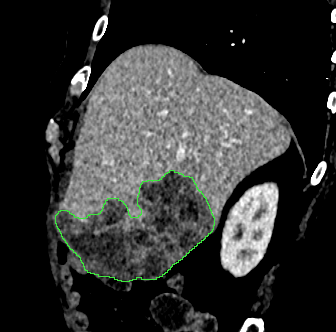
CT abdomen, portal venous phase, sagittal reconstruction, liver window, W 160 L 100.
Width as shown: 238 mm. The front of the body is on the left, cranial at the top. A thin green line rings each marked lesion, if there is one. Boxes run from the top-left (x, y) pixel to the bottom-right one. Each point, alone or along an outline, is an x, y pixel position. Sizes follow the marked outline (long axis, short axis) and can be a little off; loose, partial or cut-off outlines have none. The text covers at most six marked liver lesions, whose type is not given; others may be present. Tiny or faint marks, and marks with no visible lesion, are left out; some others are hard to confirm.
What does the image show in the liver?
There is a poorly enhancing, hypoattenuating lesion in the right liver lobe, subcapsular, measuring about 112 x 71 mm overall.
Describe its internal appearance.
It is hypoattenuating to the liver parenchyma by about 45 HU (60 versus 105 HU). It could be a cluster of lesions or two adjacent lesions that have merged.